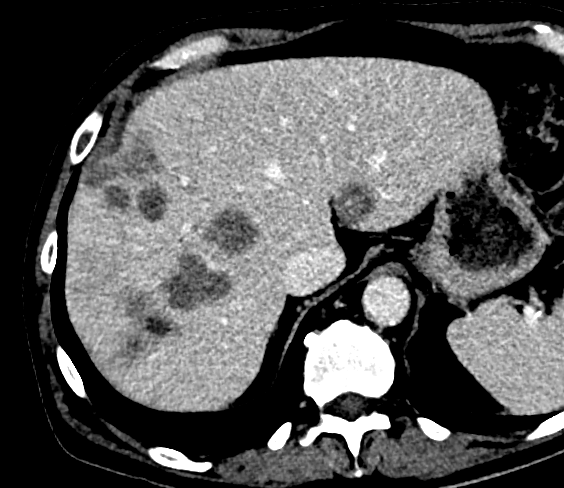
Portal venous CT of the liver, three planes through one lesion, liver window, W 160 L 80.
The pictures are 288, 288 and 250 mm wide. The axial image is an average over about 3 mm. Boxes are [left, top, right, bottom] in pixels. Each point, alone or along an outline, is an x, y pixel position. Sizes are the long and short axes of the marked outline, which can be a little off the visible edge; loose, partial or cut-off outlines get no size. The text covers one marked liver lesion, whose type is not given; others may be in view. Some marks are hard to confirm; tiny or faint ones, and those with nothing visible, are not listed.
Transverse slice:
A hypoattenuating lesion is seen mainly in the left lobe, abutting the liver capsule; it measures about 23 x 23 mm on this slice. Its attenuation is about 65 HU; the adjacent liver is about 105 HU. Its outline runs through 349,183 365,185 374,193 376,199 372,212 363,221 354,226 347,225 339,219 332,203 339,190.
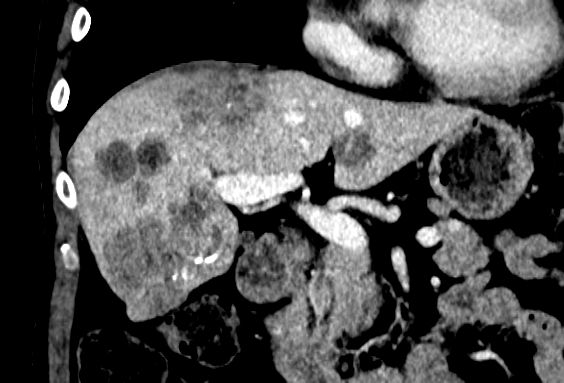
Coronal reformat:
23 x 22 mm. Its edge follows 355,127 360,127 366,131 376,148 374,157 361,169 349,169 341,165 337,161 332,147 337,135 346,129 354,129.
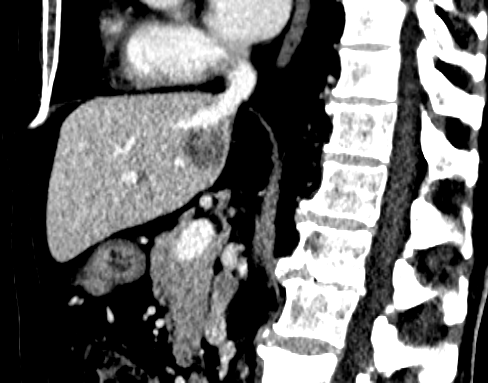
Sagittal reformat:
24 x 22 mm. Its edge follows 191,129 215,129 221,133 226,147 219,165 213,169 198,169 189,163 183,149 183,141.
Summary: The lesion has a longest axial diameter of 23 mm over all slices, spans 22 mm from top to bottom and holds about 5.5 mL.